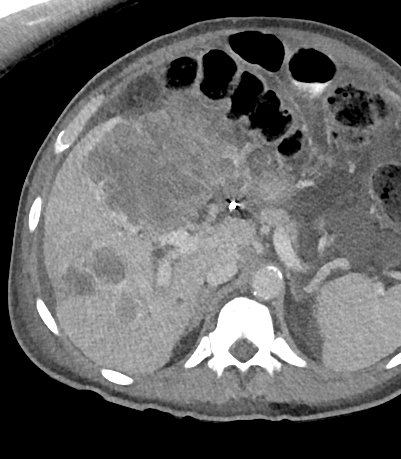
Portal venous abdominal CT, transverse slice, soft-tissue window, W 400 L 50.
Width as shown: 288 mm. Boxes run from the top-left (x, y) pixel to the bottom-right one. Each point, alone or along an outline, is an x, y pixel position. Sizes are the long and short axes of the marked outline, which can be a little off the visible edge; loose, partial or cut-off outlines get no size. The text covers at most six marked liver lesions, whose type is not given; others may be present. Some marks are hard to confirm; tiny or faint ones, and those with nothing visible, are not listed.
At least three marked liver lesions are seen on this slice. (1) Poorly enhancing, hypoattenuating mass, 11.3 x 9.7 cm, in the liver, within (85, 99) to (240, 231). (2) Hypoattenuating mass, 5.1 x 2.8 cm, in the right hepatic lobe, within (59, 248) to (125, 295). (3) Hypoattenuating focal lesion in the right lobe, posteriorly, at (129, 308). Lesion 1 is hypoattenuating to the liver parenchyma by about 45 HU (55 versus 100 HU).